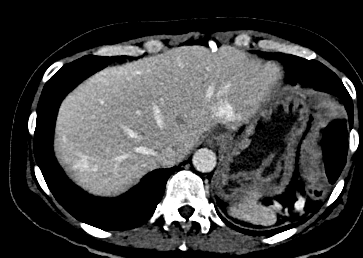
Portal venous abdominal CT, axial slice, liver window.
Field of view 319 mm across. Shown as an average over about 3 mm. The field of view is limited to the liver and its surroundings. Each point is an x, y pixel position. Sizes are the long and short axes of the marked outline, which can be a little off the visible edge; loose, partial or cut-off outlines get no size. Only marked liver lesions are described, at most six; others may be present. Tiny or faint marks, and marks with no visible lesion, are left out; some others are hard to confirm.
Description: This slice shows two marked liver lesions. (1) Hyperattenuating lesion in the left liver lobe, at (227, 112). (2) Hyperattenuating focal lesion, in the right liver lobe, at (81, 166). Lesion 1's attenuation is about 165 HU; the adjacent liver is about 110 HU.
IMPRESSION: Two liver lesions in both lobes on this slice.